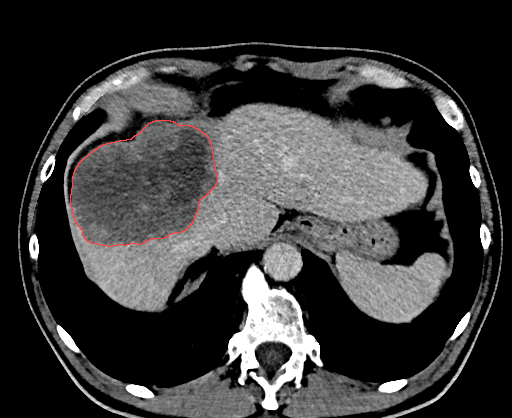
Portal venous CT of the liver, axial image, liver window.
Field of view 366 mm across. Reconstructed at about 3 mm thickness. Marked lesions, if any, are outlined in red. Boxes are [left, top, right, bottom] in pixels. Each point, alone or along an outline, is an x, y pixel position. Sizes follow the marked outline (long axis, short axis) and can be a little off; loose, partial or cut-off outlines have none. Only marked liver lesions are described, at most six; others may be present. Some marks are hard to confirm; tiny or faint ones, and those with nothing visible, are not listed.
- Findings: There is a poorly enhancing, hypoattenuating lesion mostly in the right hepatic lobe, measuring about 113 x 82 mm.
- Appearance: It measures about 45 HU against about 95 HU in the liver around it.
- Impression: Poorly enhancing, hypoattenuating lesion mostly in the right hepatic lobe, up to 11.3 cm here.